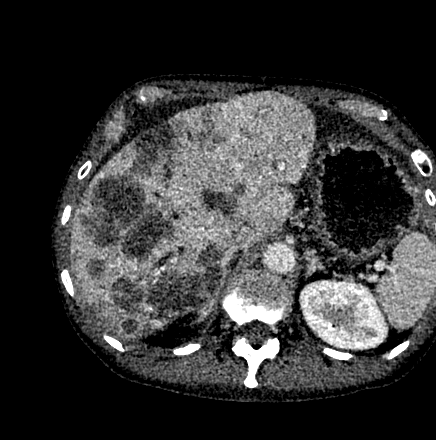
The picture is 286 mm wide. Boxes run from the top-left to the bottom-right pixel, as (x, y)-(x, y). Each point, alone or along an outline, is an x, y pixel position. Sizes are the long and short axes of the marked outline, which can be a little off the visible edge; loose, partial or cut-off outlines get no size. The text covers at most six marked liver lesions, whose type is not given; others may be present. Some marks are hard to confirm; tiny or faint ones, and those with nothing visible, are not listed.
Portal venous abdominal CT, transverse slice, narrow liver window (level 100, width 200 HU).
Description: There are four marked areas on this slice; they are parts of two liver lesions. (1a) Large hypoattenuating part mostly in the right hepatic lobe, at (119, 215). (1b) Hypoattenuating part mostly in the right hepatic lobe, 85 by 41 mm overall, outline (211, 242) (219, 244) (223, 249) (223, 280) (207, 306) (195, 316) (182, 317) (169, 323) (142, 319) (134, 332) (125, 332) (122, 324) (128, 316) (113, 299) (112, 283) (117, 278) (124, 277) (143, 284) (159, 269) (166, 268) (185, 272) (195, 265) (200, 253). (1c) Lobulated hypoattenuating part, in the liver, at (225, 202). (2) Round hypoattenuating focal lesion, 13 by 12 mm, in the right liver lobe, within (89, 260)-(105, 278). Part 1a's attenuation is about 60 HU; the adjacent liver is about 115 HU. It enhances only in part, measuring from about 30 to 105 HU. It could be a cluster of lesions or two adjacent lesions that have merged.
Impression: Multiple liver lesions. All are hypoattenuating to the liver.